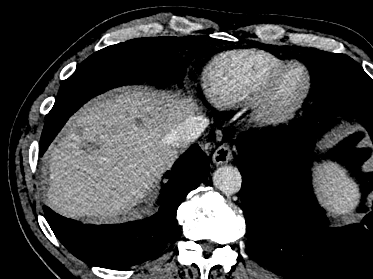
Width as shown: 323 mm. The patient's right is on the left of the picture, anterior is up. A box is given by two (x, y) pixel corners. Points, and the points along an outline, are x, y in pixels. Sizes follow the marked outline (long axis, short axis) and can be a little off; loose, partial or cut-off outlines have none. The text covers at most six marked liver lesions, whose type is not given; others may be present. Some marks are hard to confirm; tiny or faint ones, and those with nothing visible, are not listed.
CT of the liver, axial image, narrow liver window (level 70, width 200 HU).
At least two marked liver lesions are seen on this slice. (1) 19 by 10 mm hypoattenuating lesion in the right liver lobe, outline (94, 141) (98, 141) (100, 143) (101, 146) (98, 149) (90, 153) (85, 153) (80, 149) (80, 145) (82, 143). (2) Hypoattenuating lesion, in the liver, at (140, 121). Lesion 1 is hypoattenuating to the liver parenchyma by about 25 HU (60 versus 85 HU).